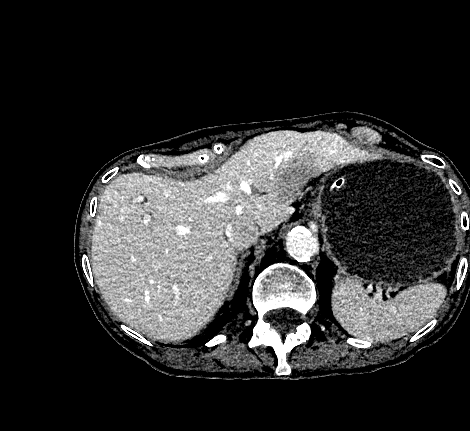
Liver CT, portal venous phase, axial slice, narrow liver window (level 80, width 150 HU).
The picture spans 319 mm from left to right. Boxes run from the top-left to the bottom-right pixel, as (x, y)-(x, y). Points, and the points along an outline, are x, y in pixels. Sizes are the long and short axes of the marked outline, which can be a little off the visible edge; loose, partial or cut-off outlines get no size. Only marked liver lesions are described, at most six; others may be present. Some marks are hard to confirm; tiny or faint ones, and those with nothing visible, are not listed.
Ovoid hypoattenuating mass lesion mostly in the left hepatic lobe, about 3.7 x 2.4 cm. Its attenuation is about 85 HU; the adjacent liver is about 115 HU. It lies within (275, 155)-(315, 201).